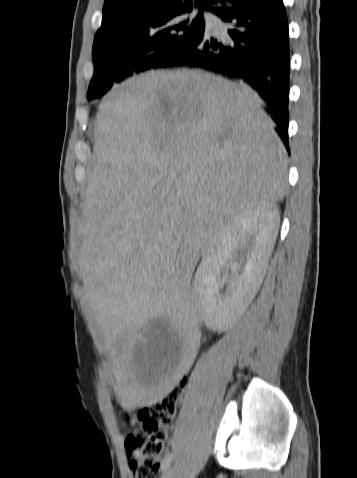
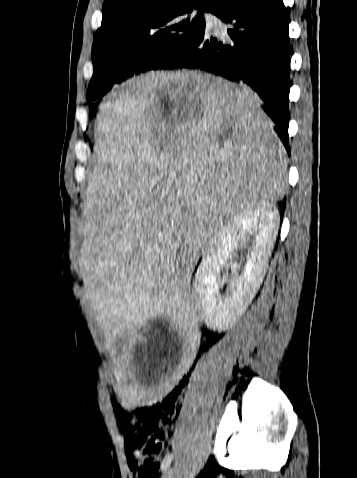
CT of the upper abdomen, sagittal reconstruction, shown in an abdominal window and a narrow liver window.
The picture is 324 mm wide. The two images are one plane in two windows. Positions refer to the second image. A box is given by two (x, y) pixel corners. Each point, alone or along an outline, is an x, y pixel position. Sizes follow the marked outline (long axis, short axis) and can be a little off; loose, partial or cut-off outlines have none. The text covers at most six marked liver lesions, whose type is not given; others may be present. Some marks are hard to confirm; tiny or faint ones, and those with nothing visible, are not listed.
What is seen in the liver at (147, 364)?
Large hypoattenuating mass mainly in the right lobe. It is hypoattenuating to the liver parenchyma by about 40 HU (35 versus 75 HU). It may consist of adjoining lesions.
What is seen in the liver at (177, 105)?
Large faintly hypoattenuating mass in the liver. Only its margin lies in this plane. It measures about 60 HU against about 75 HU in the liver around it.
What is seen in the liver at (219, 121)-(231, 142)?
Oval hypoattenuating focal lesion in the right hepatic lobe, about 21 by 12 mm. Its attenuation is about 55 HU; the adjacent liver is about 75 HU.